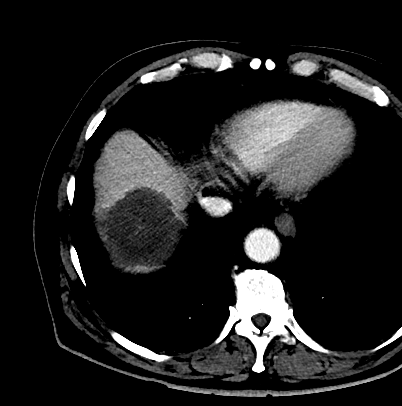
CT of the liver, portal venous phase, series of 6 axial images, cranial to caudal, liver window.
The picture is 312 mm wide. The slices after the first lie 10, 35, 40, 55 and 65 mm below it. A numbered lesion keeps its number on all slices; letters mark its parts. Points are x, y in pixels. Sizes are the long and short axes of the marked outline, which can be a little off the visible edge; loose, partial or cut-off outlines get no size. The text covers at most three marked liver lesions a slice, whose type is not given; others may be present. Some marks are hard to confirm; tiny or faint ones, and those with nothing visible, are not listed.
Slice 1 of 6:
(1) There is a large hypoattenuating lesion in the right hepatic lobe. Its attenuation is about 25 HU; the adjacent liver is about 90 HU. Location on the image: (143, 224).
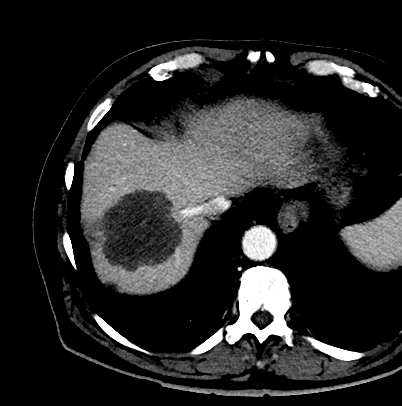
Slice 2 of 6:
(1) This slice shows a round hypoattenuating mass in the right liver lobe, about 68 by 64 mm. It is hypoattenuating to the liver parenchyma by about 65 HU (25 versus 90 HU). It is well circumscribed.
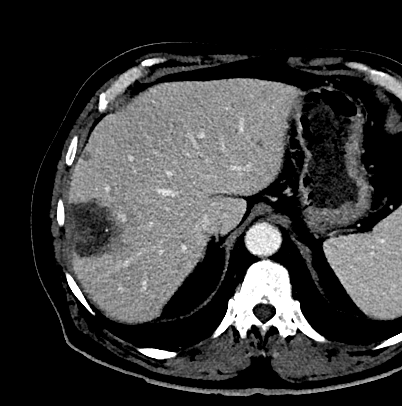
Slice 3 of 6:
This slice shows at least two marked liver lesions. (1) 45 by 40 mm rounded hypoattenuating, poorly enhancing mass lesion in the right hepatic lobe, at (91, 229). (2) Hypoattenuating focal lesion, 4 mm, in the left liver lobe, at (259, 143). Lesion 2 is too small to characterize. Lesion 1 measures about 35 HU against about 90 HU in the liver around it.
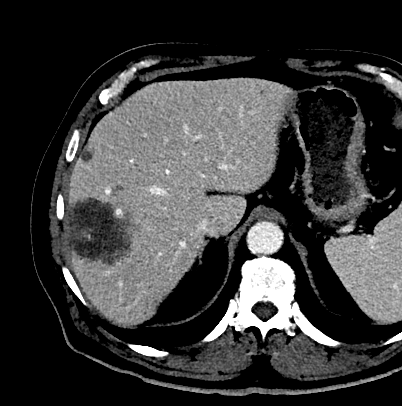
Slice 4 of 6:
This slice shows two marked liver lesions. (1) Poorly enhancing, hypoattenuating mass, 56 by 46 mm, in the right liver lobe, at (93, 231). (3) 10 by 9 mm rounded hypoattenuating lesion in the right liver lobe, at (86, 156). Lesion 1 is hypoattenuating to the liver parenchyma by about 55 HU (35 versus 90 HU).
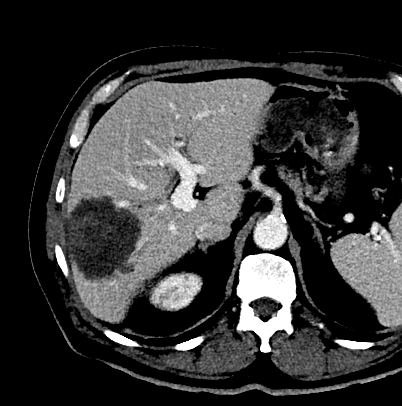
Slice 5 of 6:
(1) A rounded hypoattenuating mass lesion is seen in the right lobe; it measures about 68 by 61 mm on this slice. It measures about 25 HU against about 90 HU in the liver around it.
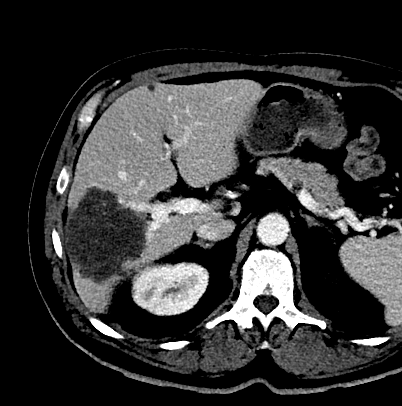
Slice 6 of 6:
Two focal liver lesions are marked on this slice. (1) Rounded hypoattenuating lesion, 74 by 66 mm, in the right liver lobe, at (101, 237). (4) 5 mm hypoattenuating lesion in the liver, at (150, 87). At this size, lesion 4 is too small to characterize. Lesion 1 measures about 25 HU against about 90 HU in the liver around it. It is well circumscribed.
IMPRESSION: Four liver lesions are marked in the scan in both lobes.